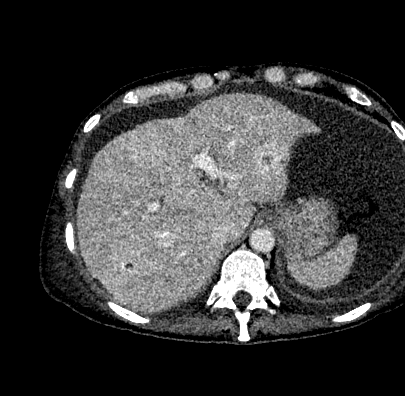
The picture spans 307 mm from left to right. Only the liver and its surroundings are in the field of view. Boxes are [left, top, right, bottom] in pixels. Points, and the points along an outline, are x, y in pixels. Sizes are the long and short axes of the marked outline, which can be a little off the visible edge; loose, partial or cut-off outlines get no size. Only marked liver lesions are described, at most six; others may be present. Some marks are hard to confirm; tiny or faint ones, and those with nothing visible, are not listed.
CT of the liver, portal venous phase, axial slice, liver window.
FINDINGS: Two focal liver lesions are marked on this slice. (1) Hypoattenuating focal lesion, 0.8 cm, in the left liver lobe, within [263, 156, 272, 164]. (2) Hypoattenuating lesion, in the right lobe, toward the back, at (128, 265). It is larger on the slices below.
Impression: Multiple liver lesions in both lobes, up to 8 mm here.